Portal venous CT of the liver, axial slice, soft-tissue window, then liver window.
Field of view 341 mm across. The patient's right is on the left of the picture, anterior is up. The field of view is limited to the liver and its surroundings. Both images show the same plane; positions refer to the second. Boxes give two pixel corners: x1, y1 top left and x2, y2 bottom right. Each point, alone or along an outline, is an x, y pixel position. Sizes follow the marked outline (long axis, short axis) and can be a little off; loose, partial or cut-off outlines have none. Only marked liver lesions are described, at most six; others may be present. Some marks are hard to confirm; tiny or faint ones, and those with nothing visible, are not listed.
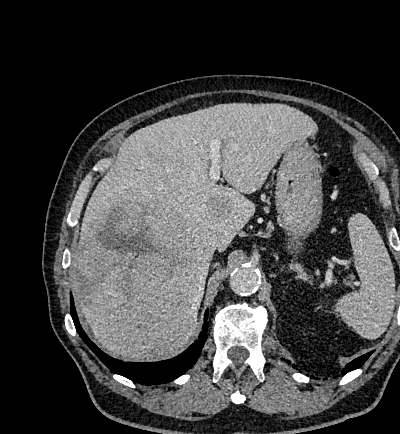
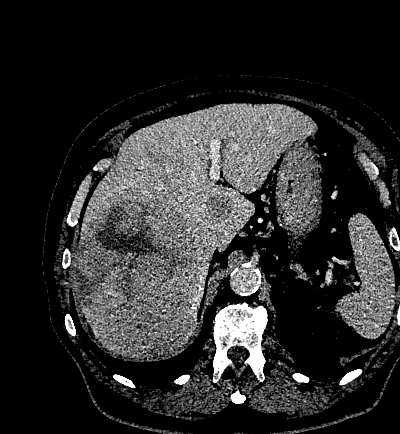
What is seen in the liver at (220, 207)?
Hypoattenuating lesion in the left liver lobe. This slice passes near its lower end. It measures about 80 HU against about 105 HU in the liver around it.
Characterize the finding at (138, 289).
Large hypoattenuating mass mainly in the right lobe. Its attenuation is about 75 HU; the adjacent liver is about 95 HU.